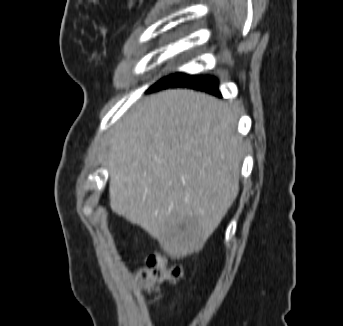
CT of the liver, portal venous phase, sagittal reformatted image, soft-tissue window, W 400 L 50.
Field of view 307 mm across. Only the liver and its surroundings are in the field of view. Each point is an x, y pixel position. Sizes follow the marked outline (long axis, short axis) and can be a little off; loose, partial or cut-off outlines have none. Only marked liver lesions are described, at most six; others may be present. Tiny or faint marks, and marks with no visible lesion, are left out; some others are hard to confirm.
A hypoattenuating lesion is seen in the right liver lobe; it measures about 39 by 31 mm on this plane. Its attenuation is about 50 HU; the adjacent liver is about 75 HU.